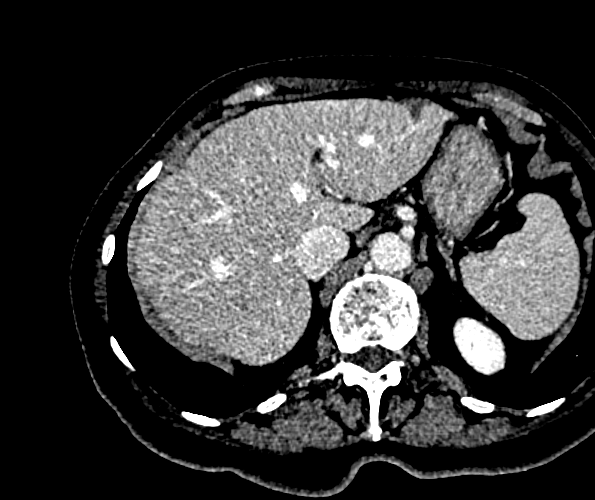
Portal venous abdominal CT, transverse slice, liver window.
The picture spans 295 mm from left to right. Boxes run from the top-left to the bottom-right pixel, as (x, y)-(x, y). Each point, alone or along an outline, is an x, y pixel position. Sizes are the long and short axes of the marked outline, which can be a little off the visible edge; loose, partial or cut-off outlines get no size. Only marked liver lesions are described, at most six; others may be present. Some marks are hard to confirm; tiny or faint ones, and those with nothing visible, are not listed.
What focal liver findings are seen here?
A poorly enhancing, hypoattenuating lesion is seen in the left liver lobe, subcapsular; it measures about 1.1 x 0.9 cm on this slice.
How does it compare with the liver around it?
It measures about 50 HU against about 130 HU in the liver around it. It is well defined.
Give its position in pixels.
Outline: (413, 99) (424, 103) (420, 116) (416, 119) (411, 116) (410, 107) (404, 104) (406, 100).